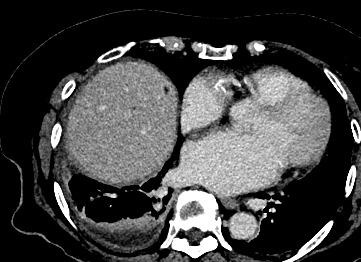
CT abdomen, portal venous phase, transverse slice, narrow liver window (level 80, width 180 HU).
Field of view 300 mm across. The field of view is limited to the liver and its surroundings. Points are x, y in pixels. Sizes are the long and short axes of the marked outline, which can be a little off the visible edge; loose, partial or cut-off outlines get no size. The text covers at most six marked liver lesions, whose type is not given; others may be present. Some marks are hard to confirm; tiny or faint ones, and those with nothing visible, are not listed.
- Findings: There is a hypoattenuating focal lesion in the left hepatic lobe, measuring about 4 mm. At this size it is too small to characterize.
- Position: (166, 90).
- Impression: Hypoattenuating focal lesion in the left hepatic lobe, up to 4 mm here.